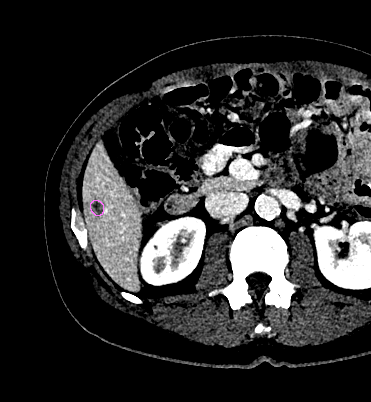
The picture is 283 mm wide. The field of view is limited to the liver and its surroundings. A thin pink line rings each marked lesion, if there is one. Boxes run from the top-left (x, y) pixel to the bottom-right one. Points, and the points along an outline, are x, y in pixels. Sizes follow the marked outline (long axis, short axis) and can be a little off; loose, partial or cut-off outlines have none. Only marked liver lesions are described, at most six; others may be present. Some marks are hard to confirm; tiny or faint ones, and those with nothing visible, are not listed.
CT abdomen with intravenous contrast, portal venous phase, transverse slice, liver window.
Poorly enhancing, hypoattenuating lesion in the right hepatic lobe, about 11 by 9 mm. It is hypoattenuating to the liver parenchyma by about 60 HU (60 versus 120 HU). It is well circumscribed.